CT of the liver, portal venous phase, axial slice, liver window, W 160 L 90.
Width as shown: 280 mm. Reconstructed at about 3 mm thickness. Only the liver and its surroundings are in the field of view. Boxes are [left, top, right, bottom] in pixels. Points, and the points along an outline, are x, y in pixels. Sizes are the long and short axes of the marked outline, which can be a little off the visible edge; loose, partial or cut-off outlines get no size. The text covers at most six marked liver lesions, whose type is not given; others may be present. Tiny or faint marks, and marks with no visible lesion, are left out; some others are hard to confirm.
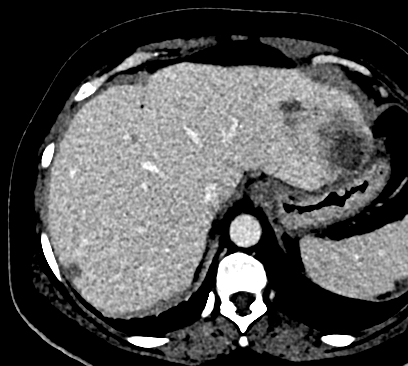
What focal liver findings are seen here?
This slice shows four marked areas, which belong to two liver lesions. (1a) Rounded poorly enhancing, hypoattenuating part, in the left liver lobe, at (345, 147). This slice passes near its upper end. (2) Round hypoattenuating lesion, 11 by 11 mm, in the right lobe, toward the back, outline 71,263 76,263 79,266 81,270 79,276 70,277 67,274 66,269. (1b) Poorly enhancing, hypoattenuating part, in the left hepatic lobe, at (288, 108). This slice passes near its upper end. (1c) Hypoattenuating part, in the left hepatic lobe, at (337, 115). It is larger on the slices below.
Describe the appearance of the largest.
Part 1a measures about 50 HU against about 100 HU in the liver around it.